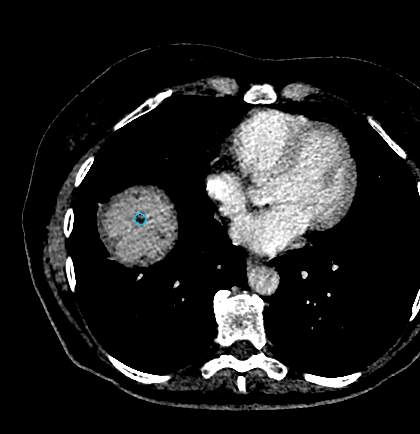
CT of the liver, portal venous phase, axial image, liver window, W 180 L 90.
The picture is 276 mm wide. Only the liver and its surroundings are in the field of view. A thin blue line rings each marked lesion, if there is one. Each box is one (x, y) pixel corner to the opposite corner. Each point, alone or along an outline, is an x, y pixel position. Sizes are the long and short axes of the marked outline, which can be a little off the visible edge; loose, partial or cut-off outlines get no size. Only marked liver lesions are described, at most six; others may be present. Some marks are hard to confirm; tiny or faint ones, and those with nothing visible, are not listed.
- Findings: This slice shows a hypoattenuating lesion in the right hepatic lobe, about 7 mm. At this size it is too small to characterize.
- Impression: Hypoattenuating lesion in the right hepatic lobe, 7 mm on this slice.